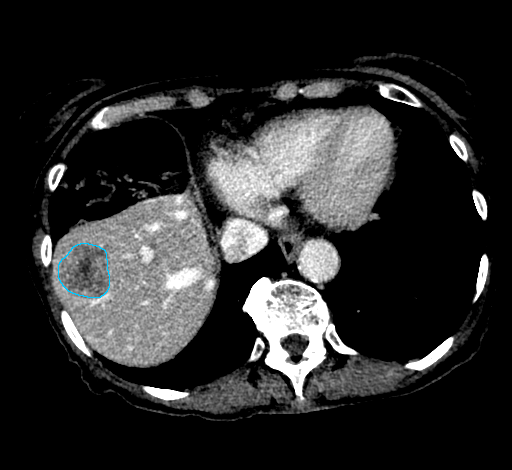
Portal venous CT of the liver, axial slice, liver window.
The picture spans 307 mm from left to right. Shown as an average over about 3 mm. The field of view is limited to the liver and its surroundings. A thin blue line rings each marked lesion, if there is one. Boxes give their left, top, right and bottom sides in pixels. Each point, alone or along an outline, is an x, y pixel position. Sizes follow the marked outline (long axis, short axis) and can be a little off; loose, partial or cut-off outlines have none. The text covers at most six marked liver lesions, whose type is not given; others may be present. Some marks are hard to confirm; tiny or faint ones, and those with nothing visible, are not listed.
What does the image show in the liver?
This slice shows a hypoattenuating mass in the right liver lobe, about 3.3 x 3.0 cm.
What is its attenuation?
It measures about 75 HU against about 105 HU in the liver around it. It enhances unevenly, from about 45 to 100 HU.